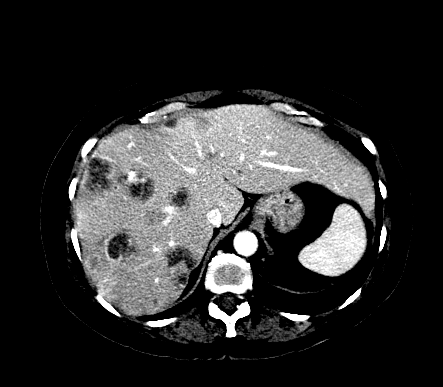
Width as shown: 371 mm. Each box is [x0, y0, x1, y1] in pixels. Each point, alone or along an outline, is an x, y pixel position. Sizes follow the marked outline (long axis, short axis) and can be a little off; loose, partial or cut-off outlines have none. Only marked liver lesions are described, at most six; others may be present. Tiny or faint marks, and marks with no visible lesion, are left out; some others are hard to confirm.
CT of the liver, transverse slice, liver window, W 150 L 80.
FINDINGS: At least six marked liver lesions are seen on this slice. (1) Large hypoattenuating mass, mostly in the right hepatic lobe, at (98, 177). (2) Hypoattenuating mass lesion, 32 x 24 mm, in the liver, subcapsular, outline 174,247 186,248 192,253 196,260 196,263 189,273 188,279 185,283 178,283 174,280 166,261 167,251. (3) Hypoattenuating lesion, in the right hepatic lobe, at (121, 245). This slice passes near its upper end. (4) 17 x 16 mm hypoattenuating lesion in the liver, outline 181,188 184,188 189,195 189,203 187,206 184,207 175,206 171,201 172,194. (5) 9 mm hypoattenuating focal lesion in the liver, outline 169,117 175,119 175,123 172,126 168,126 166,124. (6) Hypoattenuating lesion in the left lobe, at (202, 121). This slice passes near its upper end. Lesion 1's attenuation is about 50 HU; the adjacent liver is about 100 HU. Its attenuation is heterogeneous, from about 20 to 95 HU. Its outline is notched, as when neighboring lesions touch.
Summary: Multiple liver lesions in both lobes. All are hypoattenuating to the liver.